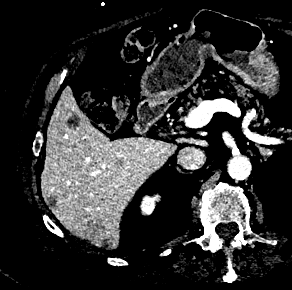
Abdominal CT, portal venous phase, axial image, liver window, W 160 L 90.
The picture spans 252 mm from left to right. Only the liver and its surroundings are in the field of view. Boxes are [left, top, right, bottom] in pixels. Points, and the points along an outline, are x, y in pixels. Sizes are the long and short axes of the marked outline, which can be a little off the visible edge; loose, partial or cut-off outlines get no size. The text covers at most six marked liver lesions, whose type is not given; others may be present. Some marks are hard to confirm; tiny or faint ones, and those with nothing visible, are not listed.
This slice shows four marked liver lesions. (1) Slightly hypoattenuating lesion in the right liver lobe, posteriorly, at (93, 230). (2) Round hypoattenuating, poorly enhancing focal lesion, 13 x 11 mm, in the right liver lobe, within [66, 115, 79, 127]. (3) 11 x 10 mm round poorly enhancing, hypoattenuating focal lesion in the right liver lobe, toward the back, subcapsular, within [101, 238, 112, 248]. (4) 10 x 8 mm round hypoattenuating, poorly enhancing lesion in the right liver lobe, posteriorly, within [47, 196, 56, 206]. Lesion 1's attenuation is about 90 HU; the adjacent liver is about 105 HU.